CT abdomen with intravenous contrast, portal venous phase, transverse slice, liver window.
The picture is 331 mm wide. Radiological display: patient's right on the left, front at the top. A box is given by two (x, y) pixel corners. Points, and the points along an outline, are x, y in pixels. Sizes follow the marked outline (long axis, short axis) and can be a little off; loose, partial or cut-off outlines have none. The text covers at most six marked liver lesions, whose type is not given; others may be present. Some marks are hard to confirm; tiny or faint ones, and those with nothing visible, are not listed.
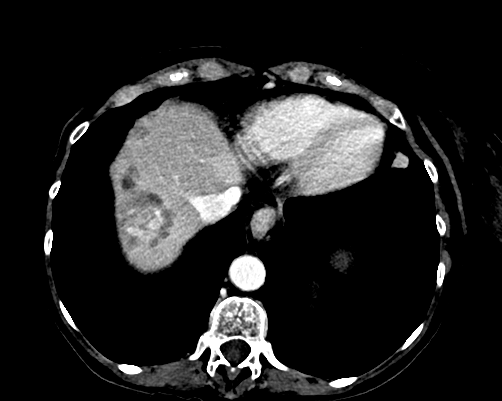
A lobulated lesion with heterogeneous contrast enhancement is seen in the liver; it measures about 5.3 x 3.3 cm overall on this slice. Its values run from about 65 to 155 HU. It could be a cluster of lesions or two adjacent lesions that have merged. Position: (119, 168)-(172, 245).